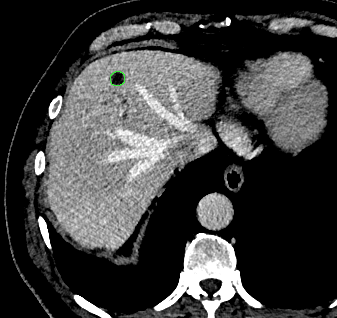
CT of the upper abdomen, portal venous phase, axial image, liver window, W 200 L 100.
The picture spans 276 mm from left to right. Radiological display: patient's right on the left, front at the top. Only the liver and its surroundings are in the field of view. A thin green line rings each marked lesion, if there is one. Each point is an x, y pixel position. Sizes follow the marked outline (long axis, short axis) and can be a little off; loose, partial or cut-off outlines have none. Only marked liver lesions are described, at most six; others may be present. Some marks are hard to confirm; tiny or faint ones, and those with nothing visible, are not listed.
- Findings: There is a hypoattenuating focal lesion in the liver, measuring about 12 x 11 mm.
- Appearance: It measures about 0 HU against about 120 HU in the liver around it. Its margin is well defined.
- Impression: Hypoattenuating focal lesion in the liver, up to 1.2 cm here.